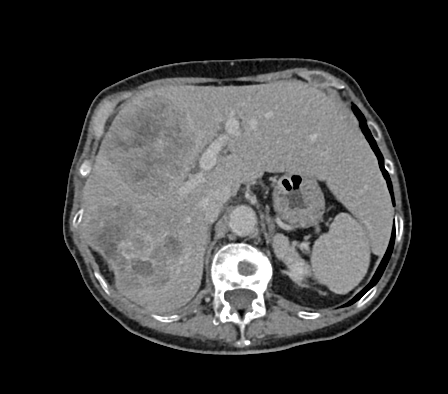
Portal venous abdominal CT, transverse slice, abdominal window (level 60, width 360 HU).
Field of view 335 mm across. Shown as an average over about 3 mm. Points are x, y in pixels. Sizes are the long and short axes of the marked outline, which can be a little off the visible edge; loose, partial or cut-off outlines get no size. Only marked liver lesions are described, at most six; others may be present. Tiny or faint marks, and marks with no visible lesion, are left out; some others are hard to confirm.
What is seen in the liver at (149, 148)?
Hypoattenuating mass in the liver, about 76 by 61 mm. Its attenuation is about 65 HU; the adjacent liver is about 85 HU.
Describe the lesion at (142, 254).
Hypoattenuating mass in the right liver lobe, about 77 by 54 mm. Its attenuation is about 65 HU; the adjacent liver is about 85 HU. It enhances only in part, measuring from about 35 to 95 HU.